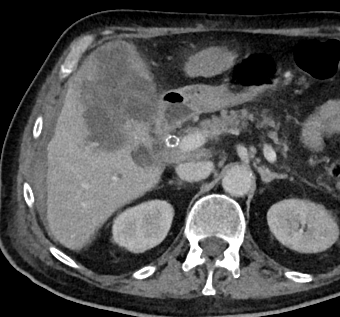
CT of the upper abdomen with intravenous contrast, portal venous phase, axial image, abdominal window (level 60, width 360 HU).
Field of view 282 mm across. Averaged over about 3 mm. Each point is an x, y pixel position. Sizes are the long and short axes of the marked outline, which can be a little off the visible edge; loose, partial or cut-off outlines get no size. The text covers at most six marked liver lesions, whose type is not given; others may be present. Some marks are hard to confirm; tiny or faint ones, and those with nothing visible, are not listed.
- Findings: There is a lobulated hypoattenuating, poorly enhancing lesion in the liver, measuring about 10.6 x 7.0 cm overall.
- Appearance: Its attenuation is about 35 HU; the adjacent liver is about 90 HU. It could be a cluster of lesions or two adjacent lesions that have merged.
- Impression: Lobulated hypoattenuating, poorly enhancing lesion in the liver, 10.6 cm on this slice.